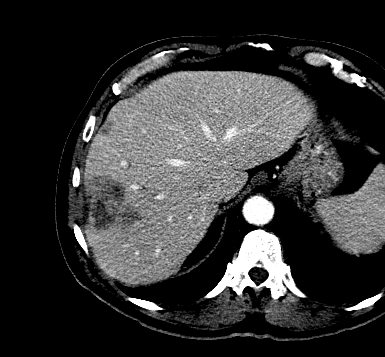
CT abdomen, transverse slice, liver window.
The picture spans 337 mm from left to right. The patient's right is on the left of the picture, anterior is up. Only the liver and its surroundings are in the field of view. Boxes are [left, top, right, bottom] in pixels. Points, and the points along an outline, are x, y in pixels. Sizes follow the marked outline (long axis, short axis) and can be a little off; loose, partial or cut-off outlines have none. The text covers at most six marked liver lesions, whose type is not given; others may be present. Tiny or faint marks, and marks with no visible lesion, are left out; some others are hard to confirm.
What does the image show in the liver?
This slice shows two marked liver lesions. (1) Hypoattenuating lesion, 5.3 x 4.2 cm, in the right liver lobe, outline 95,177 107,177 119,183 124,188 123,202 125,205 137,213 138,218 135,221 129,225 122,225 115,223 104,229 100,229 94,226 90,220 86,207 86,193 89,189 91,181. (2) Hypoattenuating lesion in the right liver lobe, toward the front, at (105, 130).
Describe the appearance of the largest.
Lesion 1 measures about 70 HU against about 105 HU in the liver around it.